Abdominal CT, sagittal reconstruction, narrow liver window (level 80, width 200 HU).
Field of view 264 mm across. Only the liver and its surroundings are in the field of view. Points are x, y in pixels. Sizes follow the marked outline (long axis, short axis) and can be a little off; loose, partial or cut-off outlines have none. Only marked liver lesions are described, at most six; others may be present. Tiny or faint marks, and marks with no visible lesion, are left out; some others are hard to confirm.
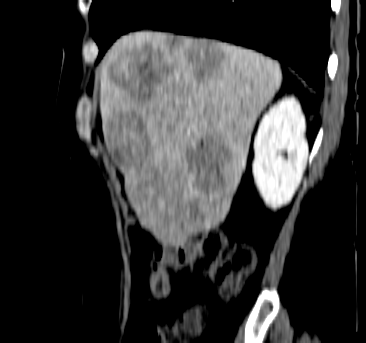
Description: This plane shows four marked areas, which belong to three liver lesions. (1) Large hypoattenuating mass mostly in the right hepatic lobe, at (175, 204). (2) 45 by 43 mm hypoattenuating lesion in the liver, at (141, 70). (3a) 31 by 28 mm hypoattenuating part mostly in the right hepatic lobe, at (206, 58). (3b) 14 by 14 mm hypoattenuating part in the liver, subcapsular, at (173, 43). Lesion 1 measures about 80 HU against about 100 HU in the liver around it. It may consist of adjoining lesions.
Summary: Multiple liver lesions. All are hypoattenuating to the liver.